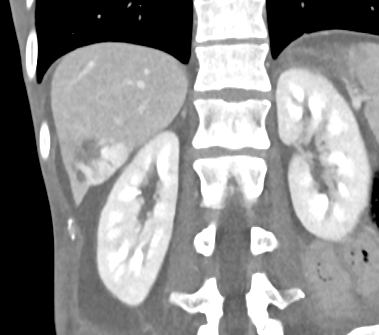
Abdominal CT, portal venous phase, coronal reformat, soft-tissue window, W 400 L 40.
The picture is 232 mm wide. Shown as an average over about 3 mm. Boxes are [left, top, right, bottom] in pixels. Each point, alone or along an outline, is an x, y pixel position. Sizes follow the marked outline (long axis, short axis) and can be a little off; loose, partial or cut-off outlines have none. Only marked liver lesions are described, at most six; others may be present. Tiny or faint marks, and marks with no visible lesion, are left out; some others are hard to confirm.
- Findings: A mass with heterogeneous contrast enhancement is seen in the right hepatic lobe; it measures about 36 x 29 mm on this plane.
- Appearance: Its values run from about 65 to 205 HU.
- Position: 90,137 96,139 97,142 122,144 124,147 129,147 130,149 130,154 123,166 116,169 111,176 105,179 101,184 88,184 85,182 84,175 81,174 80,168 76,167 74,164 75,155 78,154 82,148 83,141.
- Impression: Mass with heterogeneous contrast enhancement in the right hepatic lobe, up to 3.6 cm here.